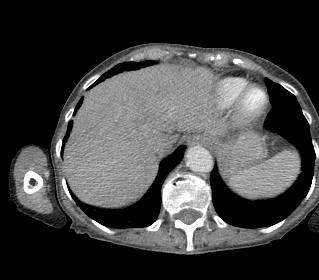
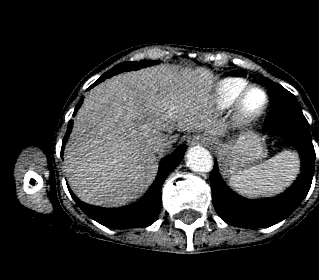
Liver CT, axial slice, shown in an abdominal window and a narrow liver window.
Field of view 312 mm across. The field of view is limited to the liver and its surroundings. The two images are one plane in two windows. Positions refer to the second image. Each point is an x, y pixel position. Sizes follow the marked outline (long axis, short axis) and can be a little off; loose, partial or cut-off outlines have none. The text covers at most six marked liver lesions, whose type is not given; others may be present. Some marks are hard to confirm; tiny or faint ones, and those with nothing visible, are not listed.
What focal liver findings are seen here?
There is a mildly hypoattenuating focal lesion in the liver. It is larger on the slices below.
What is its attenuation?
It is hypoattenuating to the liver parenchyma by about 15 HU (55 versus 70 HU).
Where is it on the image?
It lies at (146, 119).